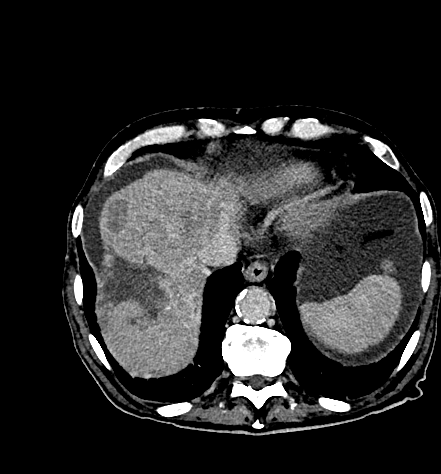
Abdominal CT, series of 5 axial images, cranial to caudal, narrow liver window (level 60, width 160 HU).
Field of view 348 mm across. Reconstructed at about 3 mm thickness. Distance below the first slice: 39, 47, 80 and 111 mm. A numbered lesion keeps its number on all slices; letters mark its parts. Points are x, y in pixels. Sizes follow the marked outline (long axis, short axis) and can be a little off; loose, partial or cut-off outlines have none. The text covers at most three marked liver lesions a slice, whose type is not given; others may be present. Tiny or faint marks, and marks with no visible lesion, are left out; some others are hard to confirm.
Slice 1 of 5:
At least two marked liver lesions are seen on this slice. (1) Oval heterogeneous mass, 104 x 71 mm, in the right liver lobe, subcapsular, at (143, 318). (2) 26 x 19 mm ovoid hypoattenuating lesion in the right liver lobe, at (115, 215).
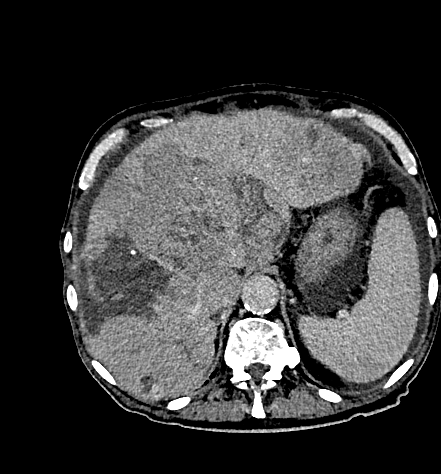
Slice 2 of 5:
This slice shows four marked liver lesions. (1) Large heterogeneous lesion mostly in the right hepatic lobe, at (153, 340). (3) Large heterogeneous mass lesion, in the liver, at (222, 199). (4) Hypoattenuating lesion in the left liver lobe, at (312, 132). Lesion 1's attenuation is heterogeneous, from about 20 to 80 HU.
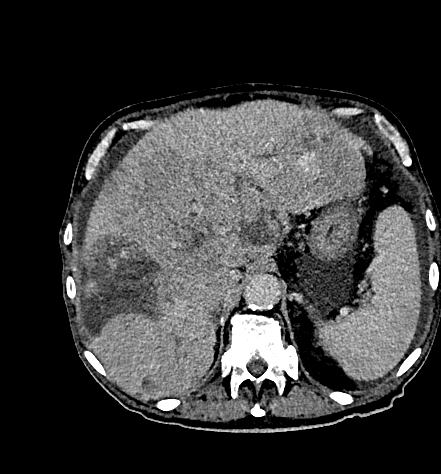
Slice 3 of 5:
This slice shows at least four marked liver lesions. (1) 136 x 84 mm oval heterogeneous mass mostly in the right hepatic lobe, at (155, 341). (3) Large heterogeneous mass lesion in the liver, at (228, 200). (5) Hypoattenuating lesion, in the liver, at (217, 314). Lesion 1 is heterogeneous, ranging from about 20 to 80 HU.
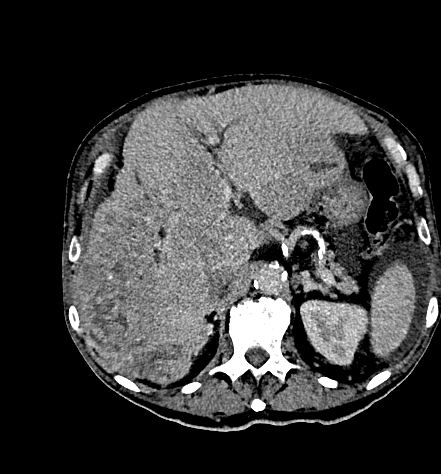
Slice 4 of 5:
There are at least four marked areas on this slice; they are parts of at least three liver lesions. (1a) Heterogeneous part in the right lobe, toward the back, at (109, 325). (1b) Hypoattenuating part in the right liver lobe, posteriorly, at (146, 357). (6) Hypoattenuating lesion in the liver, at (219, 281). Part 1a may consist of adjoining lesions.
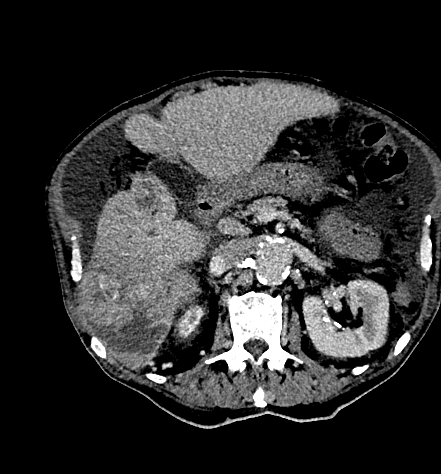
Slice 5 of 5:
This slice shows two marked liver lesions. (1) Large mildly hypoattenuating mass lesion in the right liver lobe, at (127, 283). This slice passes near its lower end. (7) 24 x 22 mm mildly hypoattenuating focal lesion mostly in the right hepatic lobe, at (147, 194). Lesion 1 is hypoattenuating to the liver parenchyma by about 15 HU (45 versus 60 HU). Its outline is notched, as when neighboring lesions touch.
Impression: Eight marked liver lesions are seen on these slices in both lobes.